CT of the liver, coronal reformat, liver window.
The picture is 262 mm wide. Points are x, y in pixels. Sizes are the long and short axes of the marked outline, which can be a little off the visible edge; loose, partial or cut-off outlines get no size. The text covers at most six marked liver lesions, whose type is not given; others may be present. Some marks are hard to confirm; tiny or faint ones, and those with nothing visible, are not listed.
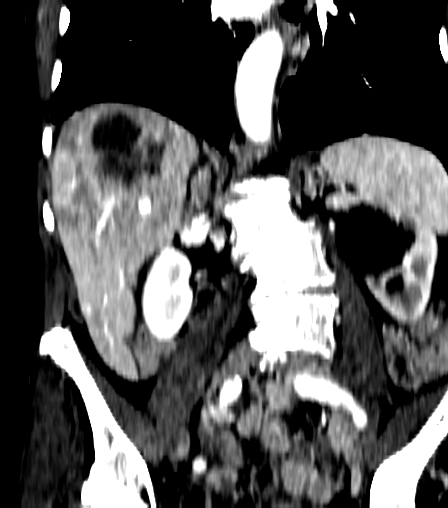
Findings: There is a hypoattenuating lesion in the right lobe, measuring about 48 by 40 mm. It measures about 50 HU against about 120 HU in the liver around it. It is heterogeneous.
Conclusion: Hypoattenuating lesion in the right lobe, up to 4.8 cm here.